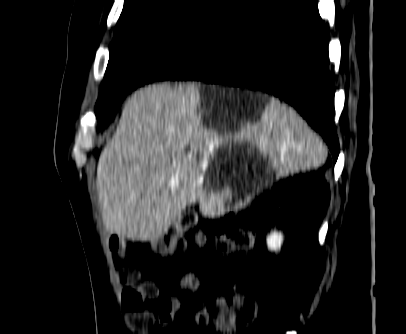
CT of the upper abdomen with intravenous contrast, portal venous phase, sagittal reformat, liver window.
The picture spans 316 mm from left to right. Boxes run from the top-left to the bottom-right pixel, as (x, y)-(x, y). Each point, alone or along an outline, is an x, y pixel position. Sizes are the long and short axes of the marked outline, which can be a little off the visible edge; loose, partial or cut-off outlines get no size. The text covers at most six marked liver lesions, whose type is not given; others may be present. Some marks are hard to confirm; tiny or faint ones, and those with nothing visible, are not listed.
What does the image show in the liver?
This plane shows two marked areas that join into one lesion outside it. (1a) Hypoattenuating part, 5.8 x 5.2 cm, in the right hepatic lobe, within (203, 142)-(276, 208). (1b) Hypoattenuating part, 5.4 x 3.8 cm, in the right lobe, subcapsular, within (200, 84)-(267, 134).
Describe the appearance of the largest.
Part 1a measures about 30 HU against about 90 HU in the liver around it.